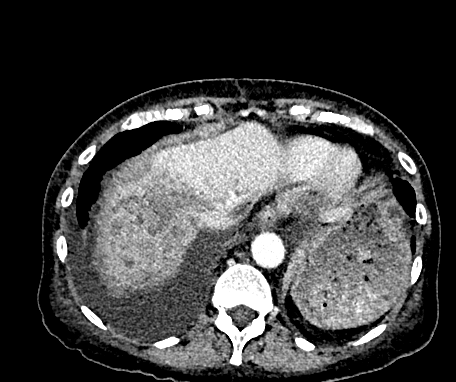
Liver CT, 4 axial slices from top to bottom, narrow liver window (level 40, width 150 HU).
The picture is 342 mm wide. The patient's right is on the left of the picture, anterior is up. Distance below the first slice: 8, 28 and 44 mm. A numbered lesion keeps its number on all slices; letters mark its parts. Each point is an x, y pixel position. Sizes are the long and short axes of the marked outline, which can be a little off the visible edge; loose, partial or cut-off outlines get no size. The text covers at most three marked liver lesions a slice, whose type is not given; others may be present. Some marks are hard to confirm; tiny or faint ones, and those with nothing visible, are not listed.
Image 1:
(1) A large almost isoattenuating lesion is seen mostly in the right hepatic lobe. Its attenuation is about 55 HU; the adjacent liver is about 60 HU. Location on the image: (163, 222).
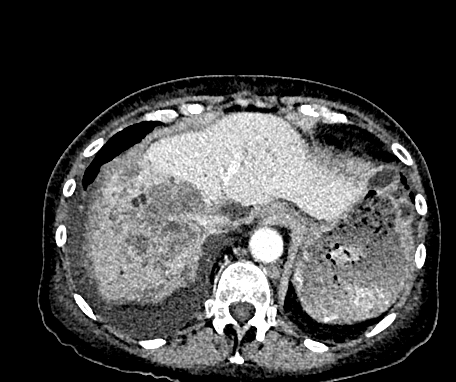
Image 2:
(1) This slice shows a large faintly hypoattenuating mass lesion mainly in the right lobe. It measures about 50 HU against about 65 HU in the liver around it. Location on the image: (160, 224).
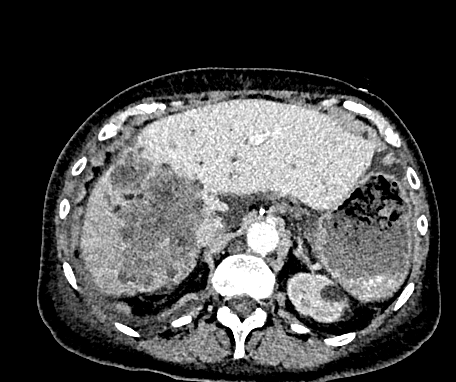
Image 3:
(1) Hypoattenuating lesion mostly in the right hepatic lobe, about 105 x 64 mm. It measures about 40 HU against about 70 HU in the liver around it.
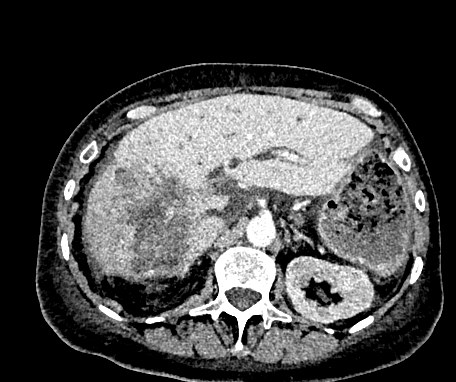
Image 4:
(1) This slice shows a hypoattenuating lesion mostly in the right hepatic lobe, about 89 x 60 mm. It is hypoattenuating to the liver parenchyma by about 25 HU (45 versus 70 HU).
Impression: These slices show one marked liver lesion in the right lobe.